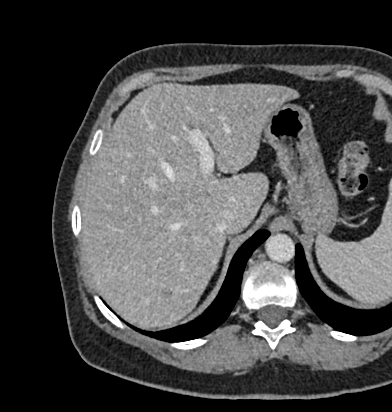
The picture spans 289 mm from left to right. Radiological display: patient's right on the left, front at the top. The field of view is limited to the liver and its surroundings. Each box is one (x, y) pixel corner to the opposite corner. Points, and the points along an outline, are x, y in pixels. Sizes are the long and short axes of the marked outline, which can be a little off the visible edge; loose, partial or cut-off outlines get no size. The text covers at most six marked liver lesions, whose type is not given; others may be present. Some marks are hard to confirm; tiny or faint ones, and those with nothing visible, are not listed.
CT of the upper abdomen with intravenous contrast, portal venous phase, transverse slice, soft-tissue window.
Hypoattenuating lesion in the right liver lobe, toward the back, about 8 mm. At this size it is too small to characterize. Its edge follows 165,289 168,289 171,292 170,296 162,296 162,292.